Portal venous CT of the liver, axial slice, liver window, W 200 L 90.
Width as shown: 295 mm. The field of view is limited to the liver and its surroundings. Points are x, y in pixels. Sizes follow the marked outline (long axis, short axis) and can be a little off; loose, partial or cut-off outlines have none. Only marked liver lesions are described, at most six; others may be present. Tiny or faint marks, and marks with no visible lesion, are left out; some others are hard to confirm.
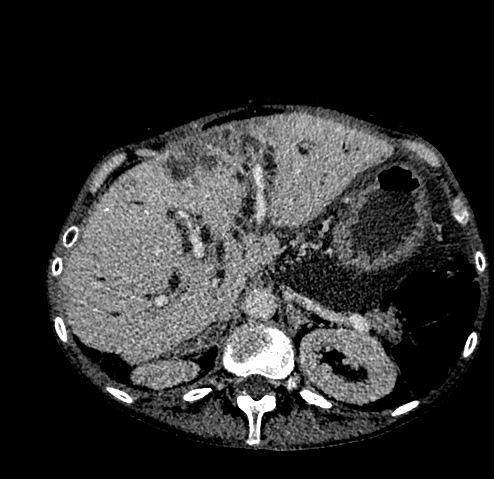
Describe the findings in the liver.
This slice shows a large lobulated hypoattenuating mass mainly in the left lobe, subcapsular.
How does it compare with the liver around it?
Its attenuation is about 65 HU; the adjacent liver is about 105 HU. It enhances only in part, measuring from about 35 to 100 HU. It may consist of adjoining lesions.
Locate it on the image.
Location on the image: (191, 151).